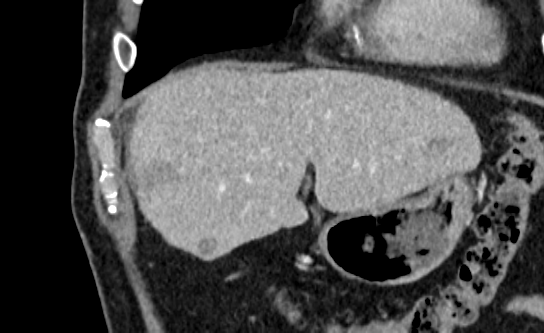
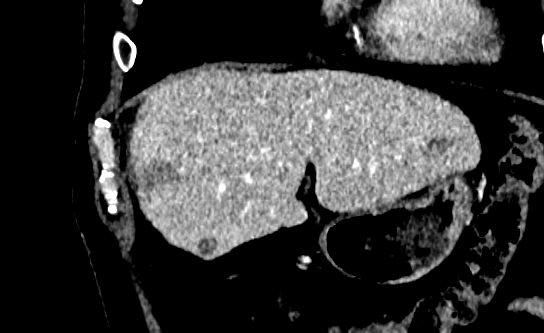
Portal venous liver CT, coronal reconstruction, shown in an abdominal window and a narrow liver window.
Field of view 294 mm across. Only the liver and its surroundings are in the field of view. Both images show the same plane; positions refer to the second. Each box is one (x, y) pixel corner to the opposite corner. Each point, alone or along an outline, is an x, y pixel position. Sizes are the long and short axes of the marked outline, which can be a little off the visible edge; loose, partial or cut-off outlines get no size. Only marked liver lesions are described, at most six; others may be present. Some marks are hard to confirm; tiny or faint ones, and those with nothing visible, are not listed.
Three marked liver lesions are seen on this plane. (1) Hypoattenuating focal lesion mostly in the right hepatic lobe, at (159, 175). This plane passes near its edge. (2) Round hypoattenuating lesion, 11 x 10 mm, in the liver, subcapsular, within (198, 239) to (215, 256). (3) Hypoattenuating lesion in the left hepatic lobe, at (437, 144). Only its margin lies in this plane. Lesion 1's attenuation is about 75 HU; the adjacent liver is about 105 HU.